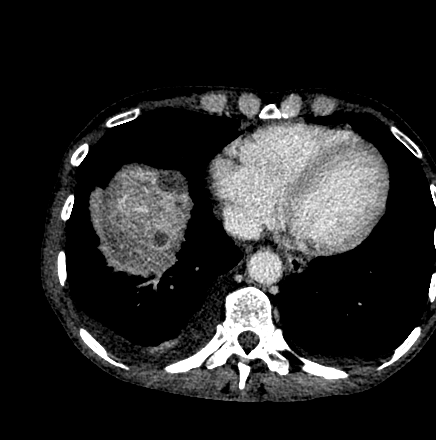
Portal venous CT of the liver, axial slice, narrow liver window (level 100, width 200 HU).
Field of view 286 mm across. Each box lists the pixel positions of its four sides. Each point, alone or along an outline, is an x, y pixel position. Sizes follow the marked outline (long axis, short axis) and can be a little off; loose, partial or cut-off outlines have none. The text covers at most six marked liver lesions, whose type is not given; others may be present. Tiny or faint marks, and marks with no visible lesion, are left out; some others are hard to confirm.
FINDINGS: One marked liver lesion appears as two separate parts on this slice. (1a) Ovoid poorly enhancing, hypoattenuating part, in the liver, at (166, 181). It is larger on the slices below. (1b) Poorly enhancing, hypoattenuating part, in the right liver lobe, at (160, 238). It is larger on the slices below. Part 1a is hypoattenuating to the liver parenchyma by about 50 HU (50 versus 100 HU).